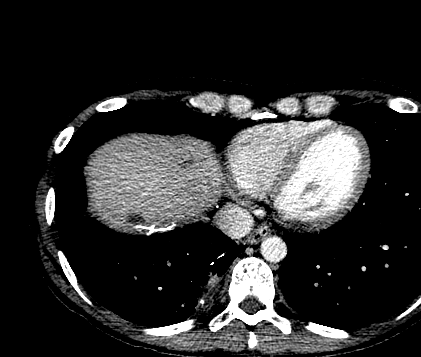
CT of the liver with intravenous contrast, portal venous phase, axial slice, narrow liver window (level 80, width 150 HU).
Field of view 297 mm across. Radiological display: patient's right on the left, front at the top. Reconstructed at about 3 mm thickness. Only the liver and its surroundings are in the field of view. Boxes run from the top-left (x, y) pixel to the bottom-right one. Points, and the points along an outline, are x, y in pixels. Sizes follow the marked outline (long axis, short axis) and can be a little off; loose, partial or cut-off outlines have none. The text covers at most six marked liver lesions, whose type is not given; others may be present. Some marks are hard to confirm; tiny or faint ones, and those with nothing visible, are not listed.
Two marked liver lesions are seen on this slice. (1) Hypoattenuating lesion, 12 x 8 mm, in the liver, outline 131,214 139,214 142,217 143,222 137,225 131,224 127,220 128,216. (2) Hypoattenuating focal lesion in the liver, at (188, 162). It is larger on the slices below. Lesion 1 is hypoattenuating to the liver parenchyma by about 50 HU (35 versus 85 HU).